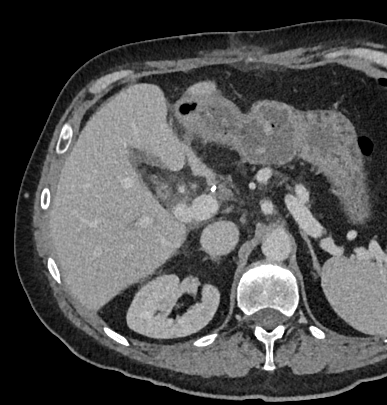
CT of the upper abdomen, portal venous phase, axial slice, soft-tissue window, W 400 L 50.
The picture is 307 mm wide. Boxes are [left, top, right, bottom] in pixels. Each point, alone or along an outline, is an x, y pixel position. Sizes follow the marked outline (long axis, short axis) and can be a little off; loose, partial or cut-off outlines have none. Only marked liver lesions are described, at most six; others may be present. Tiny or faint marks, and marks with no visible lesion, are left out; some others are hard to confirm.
{"findings": "No focal liver lesion is marked on this slice. The liver measures about 95 HU."}